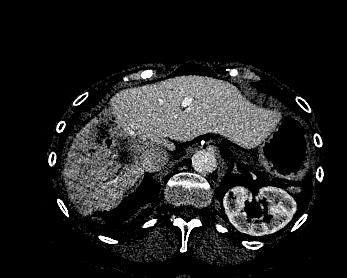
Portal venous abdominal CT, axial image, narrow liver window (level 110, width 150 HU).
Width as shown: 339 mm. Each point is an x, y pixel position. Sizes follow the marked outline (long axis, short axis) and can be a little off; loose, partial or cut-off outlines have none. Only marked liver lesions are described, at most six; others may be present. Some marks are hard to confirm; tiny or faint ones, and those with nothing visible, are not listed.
On this image: Hypoattenuating lesion mostly in the right hepatic lobe. It measures about 60 HU against about 100 HU in the liver around it. Its outline is notched, as when neighboring lesions touch. Position: (125, 153).
Summary: Hypoattenuating lesion mostly in the right hepatic lobe on this slice.